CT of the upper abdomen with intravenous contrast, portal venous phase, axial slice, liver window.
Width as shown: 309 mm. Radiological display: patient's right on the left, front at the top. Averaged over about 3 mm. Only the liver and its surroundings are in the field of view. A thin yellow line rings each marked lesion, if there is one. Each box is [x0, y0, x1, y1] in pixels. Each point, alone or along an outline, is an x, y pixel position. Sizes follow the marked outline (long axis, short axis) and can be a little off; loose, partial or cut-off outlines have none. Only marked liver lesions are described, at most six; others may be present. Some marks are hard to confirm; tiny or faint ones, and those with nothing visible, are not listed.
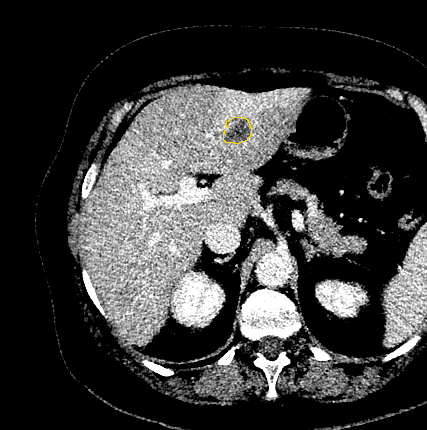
There is a round hypoattenuating, poorly enhancing lesion in the left liver lobe, measuring about 22 by 18 mm. It is hypoattenuating to the liver parenchyma by about 45 HU (35 versus 80 HU).